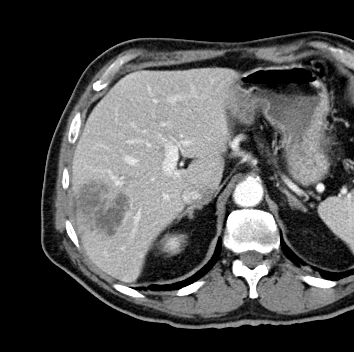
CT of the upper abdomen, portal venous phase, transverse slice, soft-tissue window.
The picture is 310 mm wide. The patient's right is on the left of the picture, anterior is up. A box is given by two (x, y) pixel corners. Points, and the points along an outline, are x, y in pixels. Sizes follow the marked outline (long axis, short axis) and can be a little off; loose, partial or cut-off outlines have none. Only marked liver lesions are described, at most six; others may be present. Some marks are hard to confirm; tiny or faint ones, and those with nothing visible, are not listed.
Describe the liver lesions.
This slice shows a hypoattenuating mass lesion in the right hepatic lobe.
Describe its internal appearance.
It measures about 55 HU against about 115 HU in the liver around it. It is partially enhancing, ranging from about 30 to 90 HU.
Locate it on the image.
It lies at (95, 205).